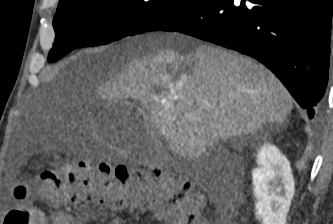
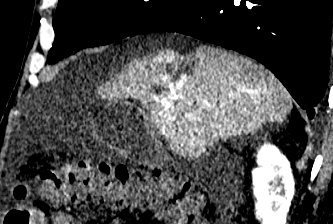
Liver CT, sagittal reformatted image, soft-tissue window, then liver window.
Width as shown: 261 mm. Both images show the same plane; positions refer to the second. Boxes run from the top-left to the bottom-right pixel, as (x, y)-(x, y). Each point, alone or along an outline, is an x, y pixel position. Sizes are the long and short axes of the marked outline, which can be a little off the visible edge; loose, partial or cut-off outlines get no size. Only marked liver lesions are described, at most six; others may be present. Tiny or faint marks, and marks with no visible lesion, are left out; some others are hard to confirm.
FINDINGS: This plane shows a lobulated heterogeneous mass mainly in the right lobe. It is heterogeneous, ranging from about 5 to 95 HU. It may consist of adjoining lesions. Location on the image: (159, 86).
Conclusion: Lobulated heterogeneous mass mainly in the right lobe.